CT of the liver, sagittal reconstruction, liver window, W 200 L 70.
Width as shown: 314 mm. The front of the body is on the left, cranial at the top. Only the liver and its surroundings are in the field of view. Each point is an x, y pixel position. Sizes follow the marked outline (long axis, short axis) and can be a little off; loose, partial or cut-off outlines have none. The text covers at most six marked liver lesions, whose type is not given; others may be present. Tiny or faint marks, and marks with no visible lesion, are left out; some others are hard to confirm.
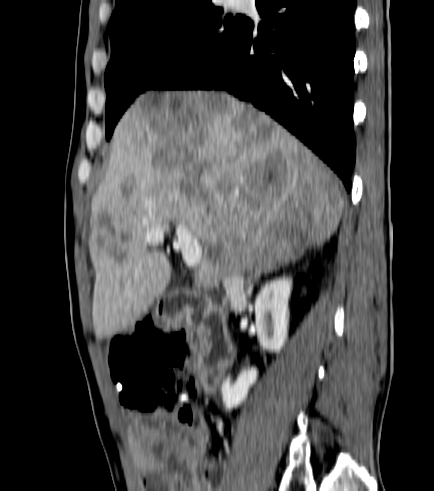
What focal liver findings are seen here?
There are at least six marked areas on this plane; they are parts of at least four liver lesions. (1a) Large part in the liver, subcapsular, at (177, 123). (1b) Heterogeneous part, in the right hepatic lobe, at (294, 227). (2) Mass lesion, 4.0 x 2.7 cm, mainly in the left lobe, at (110, 236). (1c) Part, mostly in the right hepatic lobe, at (245, 143). (3) 1.7 x 1.4 cm hypoattenuating lesion in the liver, at (215, 251). (4) 1.6 x 1.0 cm focal lesion in the liver, at (128, 187).
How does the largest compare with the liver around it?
Part 1a may consist of adjoining lesions.